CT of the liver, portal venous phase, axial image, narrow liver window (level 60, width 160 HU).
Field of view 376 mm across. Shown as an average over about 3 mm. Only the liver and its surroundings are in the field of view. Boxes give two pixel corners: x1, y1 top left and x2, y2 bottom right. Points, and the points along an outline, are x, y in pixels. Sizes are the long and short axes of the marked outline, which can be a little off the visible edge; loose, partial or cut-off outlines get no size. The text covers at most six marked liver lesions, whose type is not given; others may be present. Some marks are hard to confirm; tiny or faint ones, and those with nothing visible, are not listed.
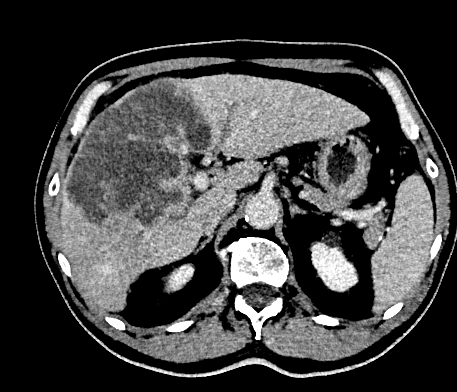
This slice shows a poorly enhancing, hypoattenuating lesion mostly in the right hepatic lobe, about 136 by 95 mm overall. It measures about 35 HU against about 75 HU in the liver around it. It may consist of adjoining lesions. Location on the image: x1=67 y1=80 x2=210 y2=225.